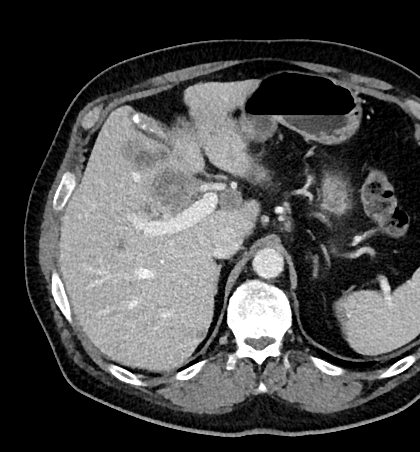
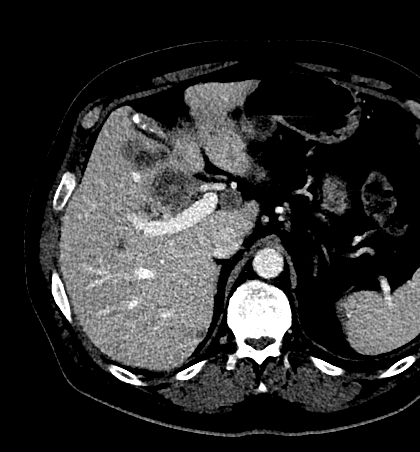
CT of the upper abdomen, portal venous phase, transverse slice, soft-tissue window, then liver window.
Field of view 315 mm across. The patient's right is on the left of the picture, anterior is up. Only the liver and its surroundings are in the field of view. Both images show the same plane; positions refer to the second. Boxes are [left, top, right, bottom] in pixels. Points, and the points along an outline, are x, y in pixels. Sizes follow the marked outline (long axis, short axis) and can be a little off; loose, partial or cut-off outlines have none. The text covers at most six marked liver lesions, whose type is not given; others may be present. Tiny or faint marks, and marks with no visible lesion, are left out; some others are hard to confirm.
This slice shows two marked liver lesions. (1) Hypoattenuating mass lesion, 66 x 46 mm overall, in the liver, outline 129,140 138,140 148,147 163,148 168,153 167,165 184,170 191,175 195,188 188,203 181,210 171,212 160,205 157,205 149,214 141,210 141,206 151,200 146,190 146,183 154,172 137,170 122,155 122,146. (2) 9 mm hypoattenuating lesion in the right lobe, within [115, 239, 125, 250]. Lesion 1 measures about 65 HU against about 105 HU in the liver around it. It could be a cluster of lesions or two adjacent lesions that have merged.